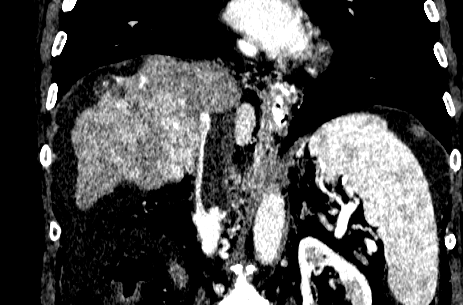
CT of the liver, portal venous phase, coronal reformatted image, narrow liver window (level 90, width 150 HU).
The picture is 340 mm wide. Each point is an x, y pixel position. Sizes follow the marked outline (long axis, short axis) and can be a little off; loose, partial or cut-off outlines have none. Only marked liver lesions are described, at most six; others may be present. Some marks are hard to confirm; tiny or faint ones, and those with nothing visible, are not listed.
Findings: One marked liver lesion appears as at least two separate parts on this plane. (1a) Large part mainly in the right lobe, at (186, 78). (1b) Hypoattenuating part in the right liver lobe, at (148, 153).